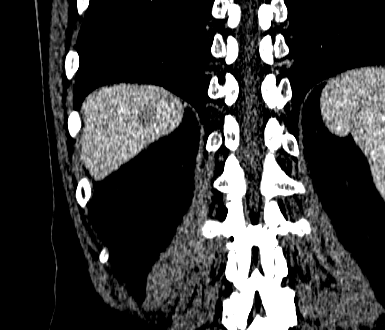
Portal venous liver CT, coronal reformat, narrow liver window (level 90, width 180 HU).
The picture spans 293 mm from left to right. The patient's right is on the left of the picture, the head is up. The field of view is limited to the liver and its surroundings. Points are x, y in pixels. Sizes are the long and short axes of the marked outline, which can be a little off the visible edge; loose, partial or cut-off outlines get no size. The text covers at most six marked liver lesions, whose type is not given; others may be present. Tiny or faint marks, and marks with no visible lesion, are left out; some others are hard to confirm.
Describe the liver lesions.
This plane shows a hypoattenuating lesion in the right liver lobe.
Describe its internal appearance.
It is hypoattenuating to the liver parenchyma by about 35 HU (75 versus 110 HU).
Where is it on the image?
Position: (144, 118).